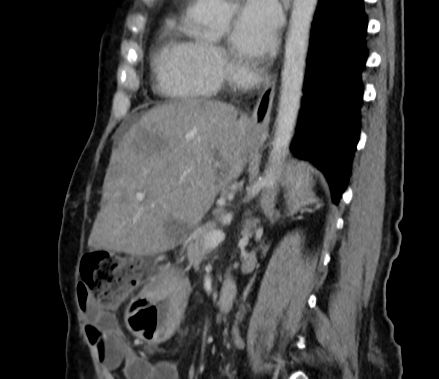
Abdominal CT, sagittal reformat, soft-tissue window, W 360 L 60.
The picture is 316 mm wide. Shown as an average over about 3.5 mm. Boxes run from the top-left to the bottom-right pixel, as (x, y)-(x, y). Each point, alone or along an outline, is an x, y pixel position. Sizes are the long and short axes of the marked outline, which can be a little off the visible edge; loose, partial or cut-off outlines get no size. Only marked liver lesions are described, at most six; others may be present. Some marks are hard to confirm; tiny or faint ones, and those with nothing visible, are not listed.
This plane shows at least three marked liver lesions. (1) 2.7 x 2.4 cm hypoattenuating lesion in the left hepatic lobe, within (130, 126)-(167, 159). (2) Hypoattenuating lesion, 2.0 x 1.7 cm, in the left hepatic lobe, within (164, 218)-(189, 242). (3) Hypoattenuating lesion, in the left hepatic lobe, at (223, 169). Lesion 1 is hypoattenuating to the liver parenchyma by about 20 HU (45 versus 65 HU).